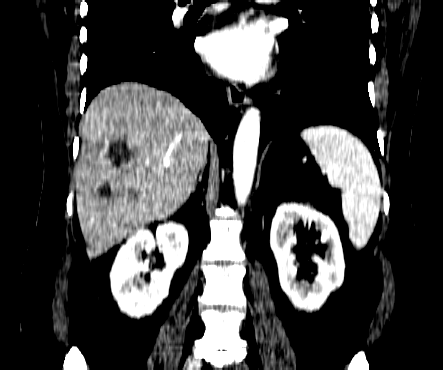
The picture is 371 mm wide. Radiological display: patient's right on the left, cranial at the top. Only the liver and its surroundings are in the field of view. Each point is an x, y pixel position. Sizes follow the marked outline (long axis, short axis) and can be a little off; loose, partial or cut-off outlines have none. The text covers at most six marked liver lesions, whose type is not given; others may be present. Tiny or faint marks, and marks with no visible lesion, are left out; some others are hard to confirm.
CT of the liver, coronal reconstruction, liver window.
Findings: One marked liver lesion appears as three separate parts on this plane. (1a) Hypoattenuating part in the right liver lobe, at (119, 153). (1b) Hypoattenuating part, 1.6 x 1.5 cm, in the right hepatic lobe, at (106, 192). (1c) Hypoattenuating part in the right hepatic lobe, at (133, 193). Part 1a measures about 30 HU against about 95 HU in the liver around it. It is heterogeneous, ranging from about 10 to 65 HU. It is well defined.